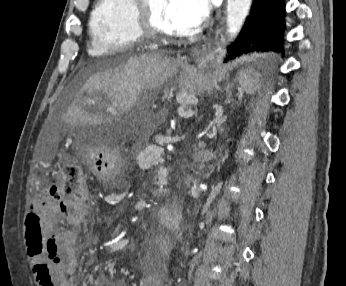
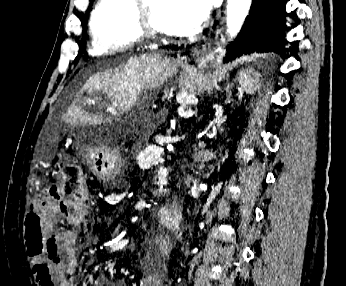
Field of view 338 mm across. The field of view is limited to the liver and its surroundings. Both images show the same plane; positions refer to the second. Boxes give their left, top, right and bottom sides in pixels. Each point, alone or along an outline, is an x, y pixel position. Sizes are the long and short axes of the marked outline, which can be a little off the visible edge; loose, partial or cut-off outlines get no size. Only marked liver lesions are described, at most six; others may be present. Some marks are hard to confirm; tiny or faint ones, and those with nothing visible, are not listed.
CT of the liver, sagittal reformat, soft-tissue window, then liver window.
There is an oval hypoattenuating lesion in the left liver lobe, measuring about 36 by 26 mm. Its attenuation is about 30 HU; the adjacent liver is about 60 HU. Its attenuation is heterogeneous, from about 5 to 80 HU. It lies within left=79, top=89, right=113, bottom=116.